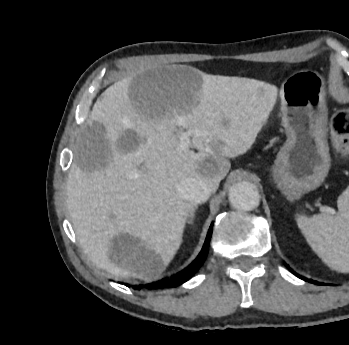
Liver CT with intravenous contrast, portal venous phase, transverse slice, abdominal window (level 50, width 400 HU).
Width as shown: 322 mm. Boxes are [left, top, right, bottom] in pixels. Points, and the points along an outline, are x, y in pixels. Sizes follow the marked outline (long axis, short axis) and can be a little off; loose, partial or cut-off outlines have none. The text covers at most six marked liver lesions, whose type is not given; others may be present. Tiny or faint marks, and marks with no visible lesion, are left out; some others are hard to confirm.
- Findings: Seven focal liver lesions are marked on this slice. (1) Ovoid poorly enhancing, hypoattenuating lesion, 71 by 51 mm, in the liver, within [129, 64, 202, 120]. (2) Hypoattenuating, poorly enhancing mass lesion in the right liver lobe, 65 by 45 mm overall, within [73, 122, 141, 171]. (3) Oval hypoattenuating mass, 56 by 32 mm, in the right liver lobe, posteriorly, abutting the liver capsule, within [108, 233, 163, 278]. (4) Poorly enhancing, hypoattenuating lesion in the liver, 38 by 27 mm overall, within [196, 139, 225, 178]. (5) 9 mm hypoattenuating lesion in the left liver lobe, within [221, 118, 230, 127]. (6) 8 mm hypoattenuating lesion in the left lobe, within [258, 89, 264, 95].
- Appearance: Lesion 1 measures about 45 HU against about 105 HU in the liver around it.
- Impression: Seven liver lesions in both lobes, the largest 7.1 cm on this slice. All are hypoattenuating to the liver.